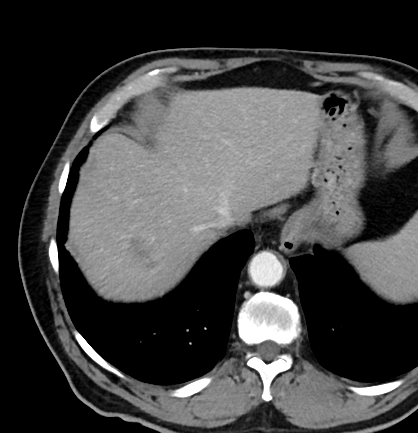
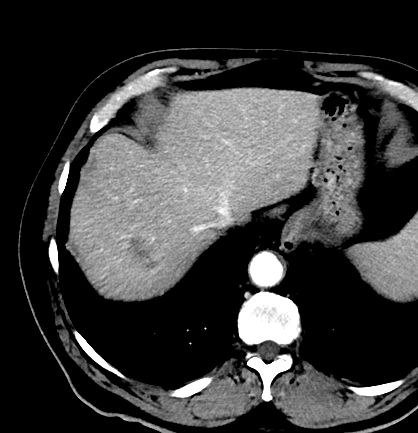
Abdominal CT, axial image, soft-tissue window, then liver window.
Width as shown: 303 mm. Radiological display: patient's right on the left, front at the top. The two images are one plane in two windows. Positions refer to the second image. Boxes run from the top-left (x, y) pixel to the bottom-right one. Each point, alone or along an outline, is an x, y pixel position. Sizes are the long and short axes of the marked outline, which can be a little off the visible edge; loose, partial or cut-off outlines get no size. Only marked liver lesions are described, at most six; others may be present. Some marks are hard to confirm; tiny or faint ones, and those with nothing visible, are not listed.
A faintly hypoattenuating lesion is seen in the right lobe; it measures about 27 x 18 mm on this slice. It is hypoattenuating to the liver parenchyma by about 15 HU (65 versus 80 HU). Its outline runs through 135,237 142,238 152,244 155,250 155,266 146,267 140,263 135,262 132,259 129,252 129,246 130,240.